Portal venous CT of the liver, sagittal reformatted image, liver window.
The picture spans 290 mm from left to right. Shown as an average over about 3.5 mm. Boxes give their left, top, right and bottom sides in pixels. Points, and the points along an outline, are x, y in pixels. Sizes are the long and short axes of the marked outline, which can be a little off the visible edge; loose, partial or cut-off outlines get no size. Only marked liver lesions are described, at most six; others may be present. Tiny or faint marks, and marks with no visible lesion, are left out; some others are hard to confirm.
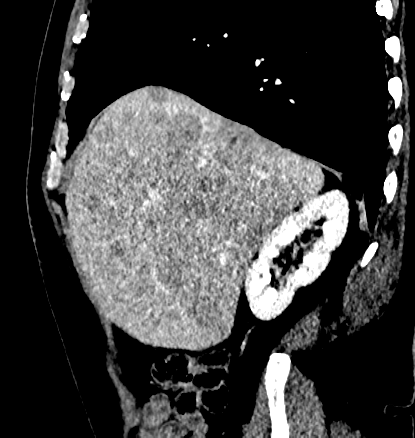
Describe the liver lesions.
This plane shows at least eight marked liver lesions. (1) Large mass lesion with heterogeneous contrast enhancement, in the liver, at (210, 197). (2) Hypoattenuating lesion in the liver, 32 by 28 mm overall, within left=157, top=113, right=199, bottom=152. (3) 24 by 20 mm rounded mildly hypoattenuating focal lesion mainly in the right lobe, within left=187, top=295, right=219, bottom=322. (4) Mildly hypoattenuating mass lesion, in the liver, at (174, 265). (5) Mildly hypoattenuating lesion in the right liver lobe, at (235, 143). (6) 14 by 12 mm hypoattenuating lesion in the liver, subcapsular, within left=149, top=87, right=166, bottom=102.
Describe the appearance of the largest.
Lesion 1 could be a cluster of lesions or two adjacent lesions that have merged.